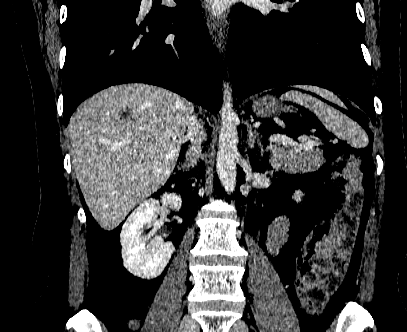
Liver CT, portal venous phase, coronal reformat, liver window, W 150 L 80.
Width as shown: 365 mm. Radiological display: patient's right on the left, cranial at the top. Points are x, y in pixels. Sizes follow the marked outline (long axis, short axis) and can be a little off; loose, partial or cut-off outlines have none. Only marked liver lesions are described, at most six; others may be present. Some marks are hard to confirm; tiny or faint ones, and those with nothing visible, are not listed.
Hypoattenuating lesion in the right lobe, about 1.1 x 0.9 cm. It measures about 40 HU against about 90 HU in the liver around it. It lies at (124, 114).